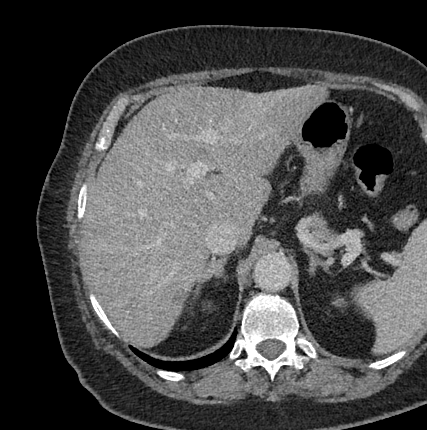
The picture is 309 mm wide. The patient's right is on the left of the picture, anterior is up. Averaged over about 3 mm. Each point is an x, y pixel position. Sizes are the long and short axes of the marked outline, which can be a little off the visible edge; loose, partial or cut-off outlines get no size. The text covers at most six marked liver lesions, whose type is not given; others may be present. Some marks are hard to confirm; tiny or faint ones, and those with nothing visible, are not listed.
Abdominal CT with intravenous contrast, portal venous phase, axial slice, abdominal window (level 40, width 400 HU).
There is a hypoattenuating lesion in the right lobe, toward the back. This slice passes near its lower end. It lies at (178, 297).